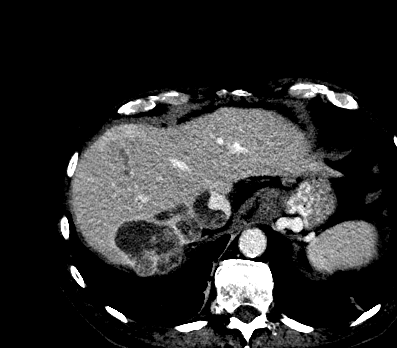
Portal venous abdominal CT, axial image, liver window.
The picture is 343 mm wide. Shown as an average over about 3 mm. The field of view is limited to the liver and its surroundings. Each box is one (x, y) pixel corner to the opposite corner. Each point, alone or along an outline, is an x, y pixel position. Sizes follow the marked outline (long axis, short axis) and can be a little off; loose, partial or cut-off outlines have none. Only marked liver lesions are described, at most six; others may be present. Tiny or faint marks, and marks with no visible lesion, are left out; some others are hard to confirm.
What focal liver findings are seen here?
This slice shows two marked areas that join into one lesion outside it. (1a) Hypoattenuating part, in the right lobe, posteriorly, at (148, 243). (1b) Poorly enhancing, hypoattenuating part, 59 by 37 mm overall, in the liver, outline 200,194 208,196 207,212 219,210 224,214 225,223 221,228 203,226 196,236 189,239 177,229 177,223 181,219 179,215 165,220 158,218 161,213 179,204 186,206 190,213.
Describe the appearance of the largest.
Part 1a's attenuation is about 50 HU; the adjacent liver is about 110 HU. It enhances only in part, measuring from about 35 to 95 HU. Its margin is well defined.